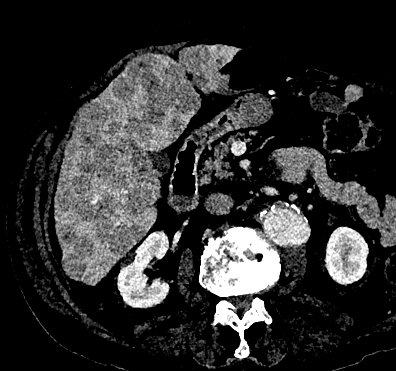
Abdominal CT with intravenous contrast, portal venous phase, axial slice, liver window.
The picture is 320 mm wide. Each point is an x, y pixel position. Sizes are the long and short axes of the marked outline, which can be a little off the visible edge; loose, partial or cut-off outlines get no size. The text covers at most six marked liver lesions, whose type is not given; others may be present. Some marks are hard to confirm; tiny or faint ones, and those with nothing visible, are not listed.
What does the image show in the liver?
One marked liver lesion appears as four separate parts on this slice. (1a) Large hypoattenuating part mostly in the right hepatic lobe, abutting the liver capsule, at (125, 165). (1b) Faintly hypoattenuating part, 2.2 x 1.8 cm, in the left liver lobe, at (194, 59). (1c) Ovoid hypoattenuating part, 1.5 x 0.9 cm, in the left hepatic lobe, at (200, 79). (1d) Hypoattenuating part in the liver, at (175, 129).
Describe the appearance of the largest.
Part 1a is hypoattenuating to the liver parenchyma by about 25 HU (70 versus 95 HU). It may consist of adjoining lesions.